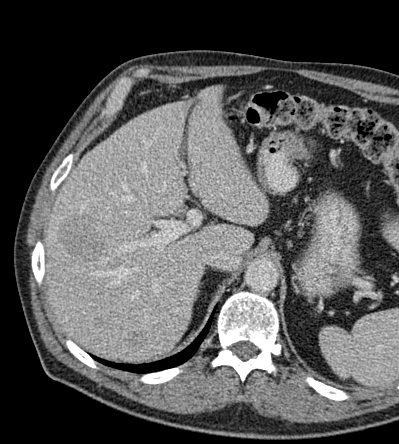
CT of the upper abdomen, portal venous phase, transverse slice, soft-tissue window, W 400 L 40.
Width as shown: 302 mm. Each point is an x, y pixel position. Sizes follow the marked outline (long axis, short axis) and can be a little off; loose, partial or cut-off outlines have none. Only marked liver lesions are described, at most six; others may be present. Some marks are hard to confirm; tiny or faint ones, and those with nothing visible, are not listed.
This slice shows two marked liver lesions. (1) 3.9 x 3.2 cm hypoattenuating mass in the right lobe, at (79, 235). (2) Hypoattenuating lesion, 1.4 x 1.2 cm, in the right hepatic lobe, at (136, 339). Lesion 1's attenuation is about 75 HU; the adjacent liver is about 100 HU.